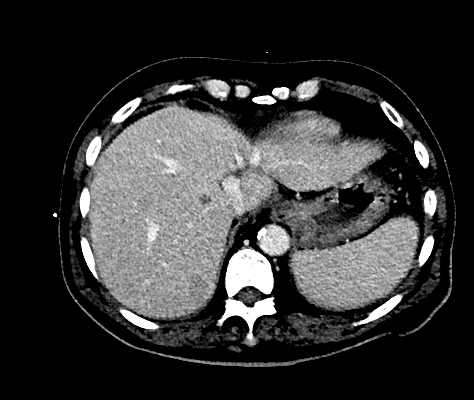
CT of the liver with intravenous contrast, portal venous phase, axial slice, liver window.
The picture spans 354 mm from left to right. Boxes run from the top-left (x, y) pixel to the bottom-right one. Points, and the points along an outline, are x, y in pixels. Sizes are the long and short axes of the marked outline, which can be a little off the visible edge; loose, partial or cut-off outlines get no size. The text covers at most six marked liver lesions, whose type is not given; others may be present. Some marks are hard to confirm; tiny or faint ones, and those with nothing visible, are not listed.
- Findings: This slice shows a hypoattenuating focal lesion in the liver, about 0.9 cm. It is too small to characterize.
- Position: Its bounding box is (199, 194) to (210, 204).
- Impression: Hypoattenuating focal lesion in the liver, 9 mm on this slice.